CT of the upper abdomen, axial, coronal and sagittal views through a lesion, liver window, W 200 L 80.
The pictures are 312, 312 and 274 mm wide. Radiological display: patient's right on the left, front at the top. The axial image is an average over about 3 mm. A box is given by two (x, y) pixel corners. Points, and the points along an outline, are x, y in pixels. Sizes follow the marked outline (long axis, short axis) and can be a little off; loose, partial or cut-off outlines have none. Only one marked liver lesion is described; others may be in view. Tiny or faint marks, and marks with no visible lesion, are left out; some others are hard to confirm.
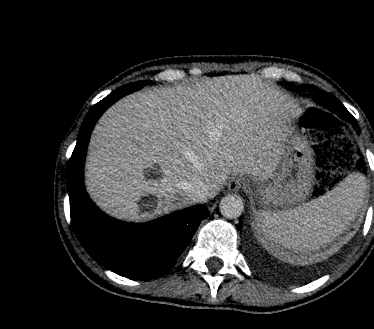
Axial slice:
This slice shows a hypoattenuating focal lesion in the right hepatic lobe, about 18 x 16 mm. It measures about 30 HU against about 85 HU in the liver around it. Its bounding box is (137, 194)-(157, 212).
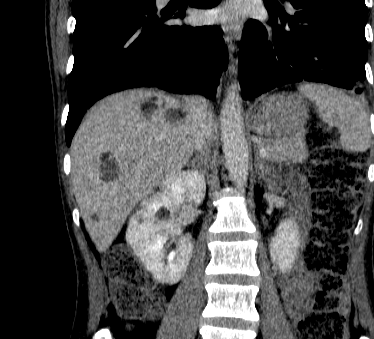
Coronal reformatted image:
19 x 14 mm. Location on the image: (140, 96)-(157, 117).
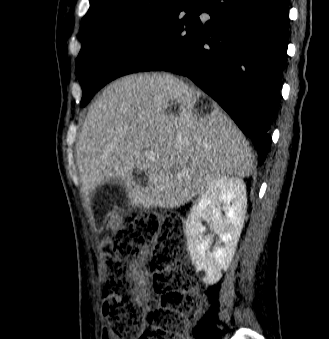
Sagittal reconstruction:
19 x 16 mm. It lies within (194, 96)-(212, 117).
IMPRESSION: The lesion spans 18 mm transverse, 16 mm anteroposterior and 19 mm craniocaudal, volume about 2.8 mL.